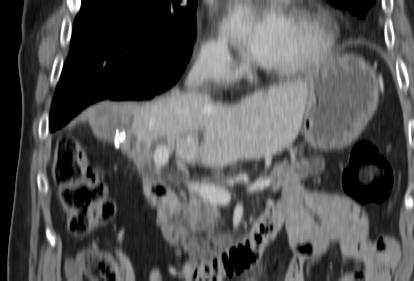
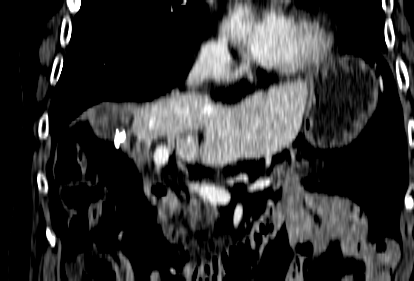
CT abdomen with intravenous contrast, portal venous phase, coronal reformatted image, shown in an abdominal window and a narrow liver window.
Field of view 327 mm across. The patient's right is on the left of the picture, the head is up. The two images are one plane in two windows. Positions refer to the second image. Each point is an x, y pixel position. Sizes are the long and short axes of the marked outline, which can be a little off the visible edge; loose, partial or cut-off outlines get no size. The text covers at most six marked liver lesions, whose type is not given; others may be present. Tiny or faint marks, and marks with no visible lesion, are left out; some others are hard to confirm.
This plane shows a heterogeneous lesion in the liver. Its attenuation is heterogeneous, from about 35 to 215 HU. It contains markedly hyperattenuating material (over 300 HU). It lies at (110, 118).